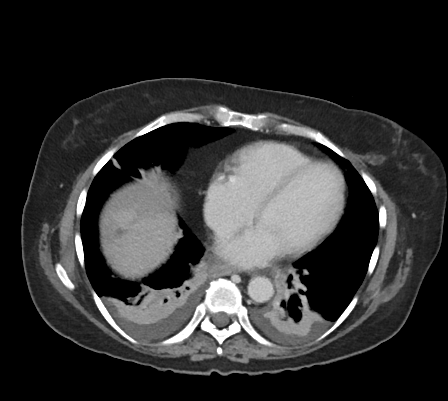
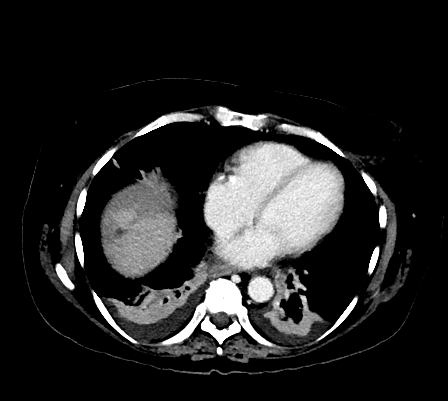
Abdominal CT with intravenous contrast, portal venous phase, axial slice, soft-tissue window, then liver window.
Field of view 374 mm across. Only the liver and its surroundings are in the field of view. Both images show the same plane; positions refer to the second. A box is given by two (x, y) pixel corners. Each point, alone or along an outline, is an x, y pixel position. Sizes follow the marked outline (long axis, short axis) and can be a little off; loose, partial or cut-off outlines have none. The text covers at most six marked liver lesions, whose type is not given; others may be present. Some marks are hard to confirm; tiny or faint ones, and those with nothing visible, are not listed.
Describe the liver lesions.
There is a hypoattenuating focal lesion in the right lobe, measuring about 7 mm. It is too small to characterize.
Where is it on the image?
It lies within (116, 229)-(123, 235).